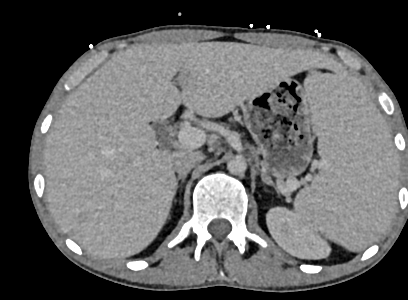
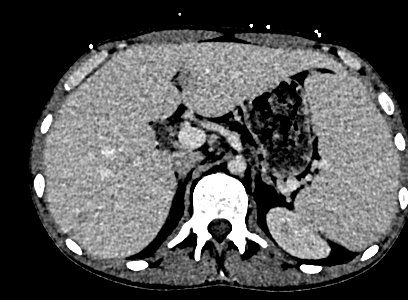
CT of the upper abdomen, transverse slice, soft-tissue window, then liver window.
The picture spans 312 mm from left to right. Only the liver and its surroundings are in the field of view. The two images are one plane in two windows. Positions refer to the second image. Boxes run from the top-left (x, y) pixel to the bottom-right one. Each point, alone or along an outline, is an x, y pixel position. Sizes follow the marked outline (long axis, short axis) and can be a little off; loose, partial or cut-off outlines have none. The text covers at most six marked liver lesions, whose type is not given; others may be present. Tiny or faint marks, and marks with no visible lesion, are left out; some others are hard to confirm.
Findings: A faintly hypoattenuating lesion is seen in the liver. Its attenuation is about 75 HU; the adjacent liver is about 90 HU. It lies at (185, 75).
Summary: Faintly hypoattenuating lesion in the liver.